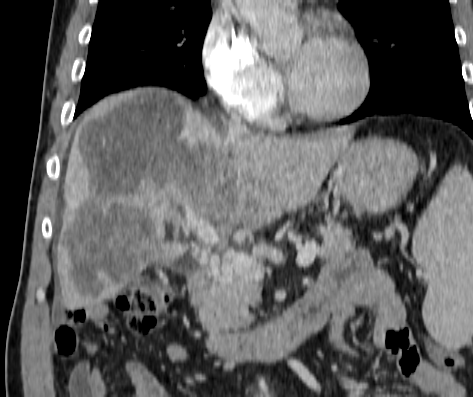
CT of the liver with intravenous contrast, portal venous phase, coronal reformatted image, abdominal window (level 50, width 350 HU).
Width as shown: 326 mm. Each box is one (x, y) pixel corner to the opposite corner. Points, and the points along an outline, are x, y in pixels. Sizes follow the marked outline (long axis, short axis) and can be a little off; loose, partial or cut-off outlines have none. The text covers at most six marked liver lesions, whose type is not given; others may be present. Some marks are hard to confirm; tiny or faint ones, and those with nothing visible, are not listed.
- Findings: A large hypoattenuating mass lesion is seen mainly in the right lobe.
- Appearance: It is hypoattenuating to the liver parenchyma by about 50 HU (35 versus 85 HU). It is partially enhancing, ranging from about 10 to 65 HU. It could be a cluster of lesions or two adjacent lesions that have merged.
- Position: (137, 143).
- Impression: Large hypoattenuating mass lesion mainly in the right lobe on this plane.